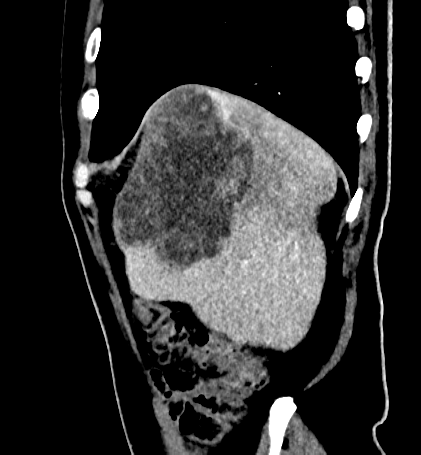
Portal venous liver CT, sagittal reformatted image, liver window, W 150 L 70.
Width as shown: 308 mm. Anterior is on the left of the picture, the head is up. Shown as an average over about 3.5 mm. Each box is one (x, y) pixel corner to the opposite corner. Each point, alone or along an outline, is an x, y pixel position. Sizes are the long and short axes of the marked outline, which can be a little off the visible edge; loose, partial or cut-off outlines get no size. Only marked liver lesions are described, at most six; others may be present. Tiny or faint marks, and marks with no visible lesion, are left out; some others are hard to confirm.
Findings: This plane shows a large hypoattenuating, poorly enhancing lesion in the right hepatic lobe, subcapsular. Its attenuation is about 40 HU; the adjacent liver is about 90 HU. Location on the image: (195, 172).
IMPRESSION: Large hypoattenuating, poorly enhancing lesion in the right hepatic lobe.